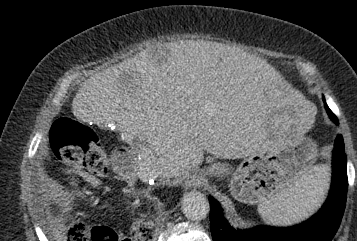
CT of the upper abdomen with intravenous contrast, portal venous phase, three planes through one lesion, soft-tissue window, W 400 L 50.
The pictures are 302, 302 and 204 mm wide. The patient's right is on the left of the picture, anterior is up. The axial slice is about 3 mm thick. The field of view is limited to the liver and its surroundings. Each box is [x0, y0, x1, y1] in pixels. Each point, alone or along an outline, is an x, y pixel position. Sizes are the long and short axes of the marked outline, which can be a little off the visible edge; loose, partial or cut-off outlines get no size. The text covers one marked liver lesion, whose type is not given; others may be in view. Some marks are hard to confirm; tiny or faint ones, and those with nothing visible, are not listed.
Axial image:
There is a hypoattenuating mass lesion in the liver, measuring about 3.5 x 3.4 cm. It is hypoattenuating to the liver parenchyma by about 20 HU (60 versus 80 HU). Position: [265, 106, 299, 142].
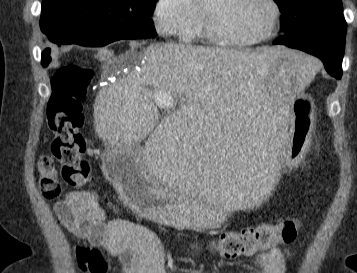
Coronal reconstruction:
3.7 x 2.8 cm. Location on the image: [265, 56, 298, 98].
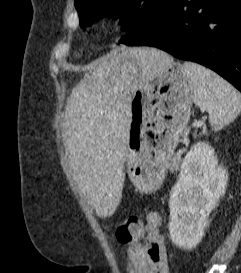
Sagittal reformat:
Location on the image: (127, 77).
Impression: Hypoattenuating mass lesion in the liver.